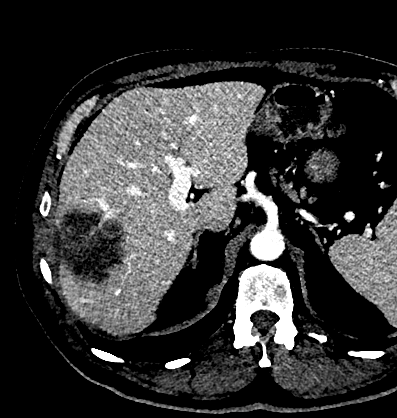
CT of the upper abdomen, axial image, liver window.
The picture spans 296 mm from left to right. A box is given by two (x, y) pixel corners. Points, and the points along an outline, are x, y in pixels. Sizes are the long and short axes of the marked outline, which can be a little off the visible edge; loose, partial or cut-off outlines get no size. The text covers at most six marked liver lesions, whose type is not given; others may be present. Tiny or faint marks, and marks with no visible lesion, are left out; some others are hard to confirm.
This slice shows a large hypoattenuating mass in the right liver lobe. It measures about 40 HU against about 95 HU in the liver around it. Position: (90, 247).